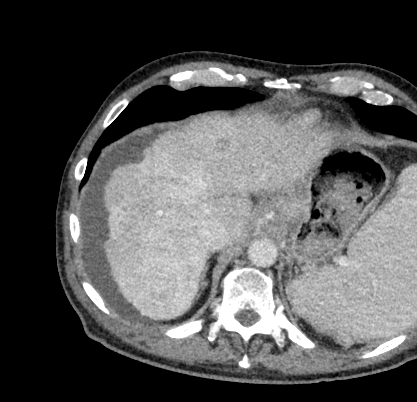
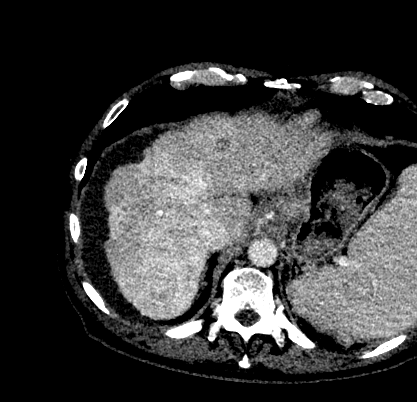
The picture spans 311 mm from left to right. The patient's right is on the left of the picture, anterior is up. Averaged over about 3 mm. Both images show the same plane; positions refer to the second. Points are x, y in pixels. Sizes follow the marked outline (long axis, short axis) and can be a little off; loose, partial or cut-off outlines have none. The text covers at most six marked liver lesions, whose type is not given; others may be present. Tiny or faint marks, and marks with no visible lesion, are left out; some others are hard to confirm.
Portal venous abdominal CT, transverse slice, shown in an abdominal window and a narrow liver window.
{"findings": "Rounded hypoattenuating lesion in the left lobe, about 10 by 9 mm.", "appearance": "Its attenuation is about 95 HU; the adjacent liver is about 120 HU.", "position": "(223, 144).", "impression": "Rounded hypoattenuating lesion in the left lobe, up to 1.0 cm here."}